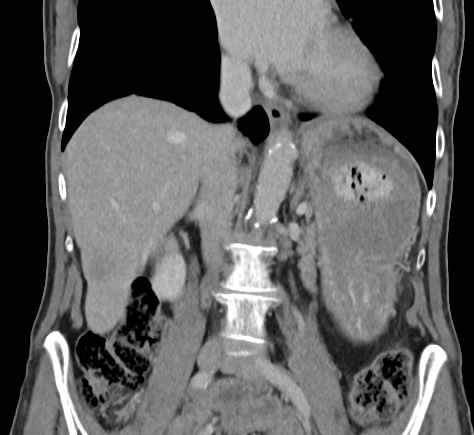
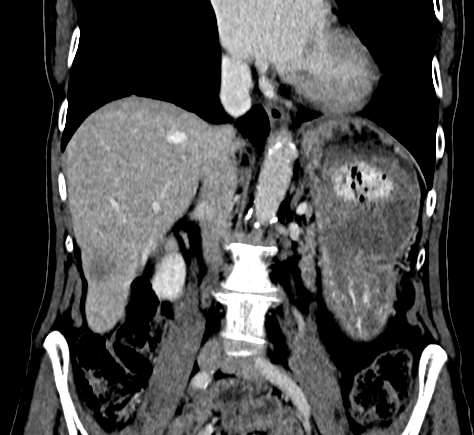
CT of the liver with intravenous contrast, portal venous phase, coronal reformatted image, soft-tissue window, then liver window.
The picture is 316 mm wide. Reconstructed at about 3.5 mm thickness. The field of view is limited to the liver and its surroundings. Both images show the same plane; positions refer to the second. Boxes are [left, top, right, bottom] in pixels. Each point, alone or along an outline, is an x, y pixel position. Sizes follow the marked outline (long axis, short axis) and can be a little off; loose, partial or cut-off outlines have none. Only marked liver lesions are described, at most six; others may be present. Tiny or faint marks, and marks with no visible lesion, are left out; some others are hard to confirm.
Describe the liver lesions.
This plane shows a hypoattenuating lesion in the right hepatic lobe.
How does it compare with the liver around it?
Its attenuation is about 75 HU; the adjacent liver is about 95 HU.
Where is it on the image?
Position: (101, 264).